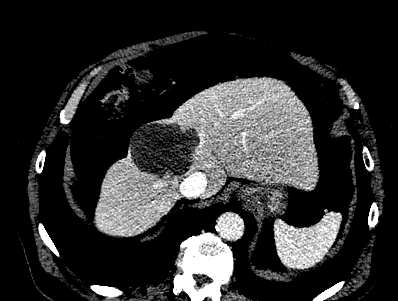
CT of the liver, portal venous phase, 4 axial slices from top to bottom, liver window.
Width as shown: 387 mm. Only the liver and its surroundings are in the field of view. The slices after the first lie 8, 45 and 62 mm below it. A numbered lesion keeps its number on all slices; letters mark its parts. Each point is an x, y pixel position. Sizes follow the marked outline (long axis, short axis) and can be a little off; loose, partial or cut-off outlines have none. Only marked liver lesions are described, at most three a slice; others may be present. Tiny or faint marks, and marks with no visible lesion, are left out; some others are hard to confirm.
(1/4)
(1) There is a hypoattenuating lesion in the liver, subcapsular, measuring about 68 by 53 mm. Its attenuation is about 25 HU; the adjacent liver is about 105 HU. Its margin is well defined.
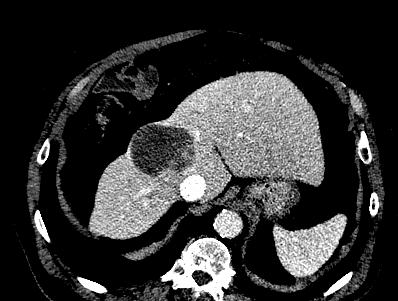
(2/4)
(1) There is a hypoattenuating lesion in the liver, measuring about 63 by 50 mm. It is hypoattenuating to the liver parenchyma by about 70 HU (35 versus 105 HU). Its margin is well defined.
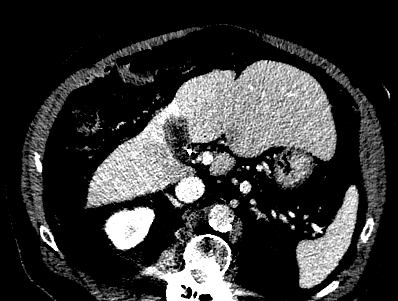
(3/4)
(2) Hypoattenuating lesion in the left liver lobe. Its attenuation is about 70 HU; the adjacent liver is about 100 HU. Location on the image: (232, 133).
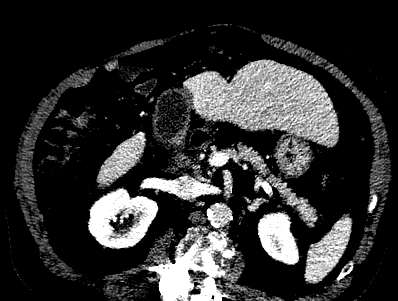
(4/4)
No marked lesion here.
Impression: Two liver lesions are marked in the scan. The largest is 6.7 x 5.3 x 6.0 cm in extent (transverse x anteroposterior x craniocaudal), about 110 mL.